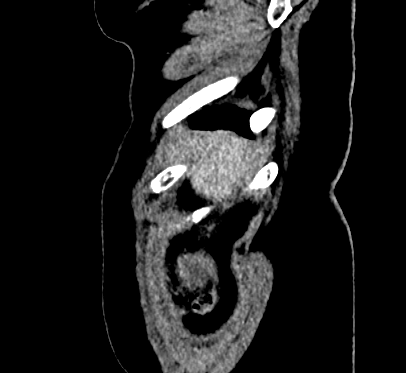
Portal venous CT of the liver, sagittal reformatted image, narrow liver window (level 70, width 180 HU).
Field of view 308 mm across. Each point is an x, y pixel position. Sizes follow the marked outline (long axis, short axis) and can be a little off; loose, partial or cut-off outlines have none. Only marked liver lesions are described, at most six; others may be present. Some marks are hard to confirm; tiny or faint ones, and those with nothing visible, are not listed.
A hypoattenuating, poorly enhancing focal lesion is seen in the right hepatic lobe. Its attenuation is about 40 HU; the adjacent liver is about 95 HU. It lies at (198, 277).